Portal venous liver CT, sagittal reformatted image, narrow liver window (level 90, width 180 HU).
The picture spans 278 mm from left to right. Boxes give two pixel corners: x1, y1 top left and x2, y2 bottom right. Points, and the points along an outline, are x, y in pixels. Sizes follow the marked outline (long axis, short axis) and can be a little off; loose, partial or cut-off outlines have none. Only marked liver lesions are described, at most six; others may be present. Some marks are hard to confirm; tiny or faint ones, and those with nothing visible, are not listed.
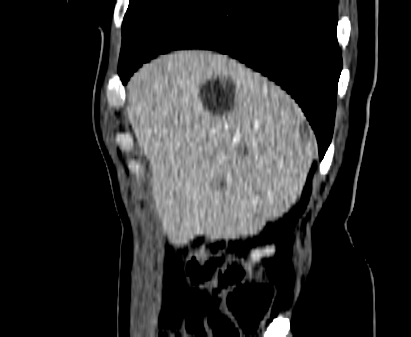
On this image: This plane shows four marked liver lesions. (1) Rounded poorly enhancing, hypoattenuating lesion, 28 x 25 mm, in the right liver lobe, within x1=199 y1=75 x2=234 y2=114. (2) 14 x 10 mm ovoid hypoattenuating focal lesion in the right lobe, toward the back, within x1=299 y1=124 x2=313 y2=141. (3) Hypoattenuating focal lesion in the right hepatic lobe, at (218, 185). (4) 7 x 4 mm hypoattenuating lesion in the right lobe, within x1=242 y1=146 x2=247 y2=154. Lesion 4 is too small to characterize. Lesion 1's attenuation is about 40 HU; the adjacent liver is about 110 HU.
Impression: Four liver lesions in the right lobe, the largest 2.8 cm on this plane. All are hypoattenuating to the liver.